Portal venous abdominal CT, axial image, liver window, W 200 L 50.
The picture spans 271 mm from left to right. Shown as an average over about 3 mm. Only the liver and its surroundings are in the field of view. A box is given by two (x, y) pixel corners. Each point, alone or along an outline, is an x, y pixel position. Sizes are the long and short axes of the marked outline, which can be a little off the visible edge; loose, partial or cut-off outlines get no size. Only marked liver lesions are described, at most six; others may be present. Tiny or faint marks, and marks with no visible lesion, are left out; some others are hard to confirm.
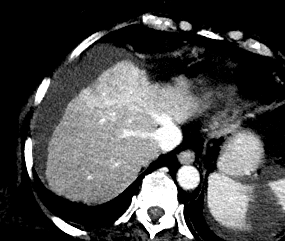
A large faintly hyperattenuating mass lesion is seen in the liver. It is hyperattenuating to the liver parenchyma by about 10 HU (95 versus 85 HU). Location on the image: (114, 87).